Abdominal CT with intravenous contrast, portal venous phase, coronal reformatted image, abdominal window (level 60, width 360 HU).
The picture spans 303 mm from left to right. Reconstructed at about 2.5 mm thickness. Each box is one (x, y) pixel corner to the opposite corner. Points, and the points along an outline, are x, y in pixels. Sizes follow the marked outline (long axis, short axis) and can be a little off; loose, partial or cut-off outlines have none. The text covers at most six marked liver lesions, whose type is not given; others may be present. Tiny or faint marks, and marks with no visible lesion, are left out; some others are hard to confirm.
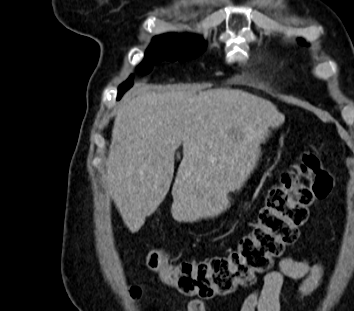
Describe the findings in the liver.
A rounded hypoattenuating lesion is seen in the left hepatic lobe; it measures about 16 by 14 mm on this plane.
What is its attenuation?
It measures about 55 HU against about 80 HU in the liver around it.
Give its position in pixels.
Its outline runs through 232,126 240,127 244,133 243,139 240,140 239,142 234,142 228,136 227,131.